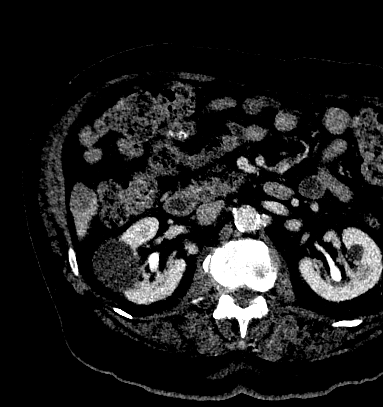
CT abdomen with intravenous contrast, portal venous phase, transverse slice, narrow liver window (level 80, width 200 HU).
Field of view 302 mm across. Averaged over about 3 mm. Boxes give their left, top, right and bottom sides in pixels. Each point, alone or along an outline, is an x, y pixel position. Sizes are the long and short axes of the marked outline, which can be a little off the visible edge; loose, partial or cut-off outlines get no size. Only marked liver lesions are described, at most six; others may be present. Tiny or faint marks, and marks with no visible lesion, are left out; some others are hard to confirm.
This slice shows a focal lesion in the right hepatic lobe. It is larger on the slices above. Position: (80, 201).